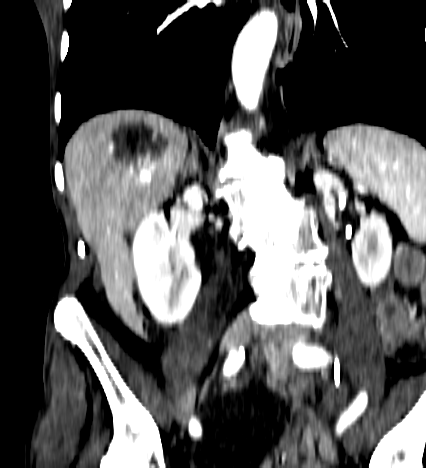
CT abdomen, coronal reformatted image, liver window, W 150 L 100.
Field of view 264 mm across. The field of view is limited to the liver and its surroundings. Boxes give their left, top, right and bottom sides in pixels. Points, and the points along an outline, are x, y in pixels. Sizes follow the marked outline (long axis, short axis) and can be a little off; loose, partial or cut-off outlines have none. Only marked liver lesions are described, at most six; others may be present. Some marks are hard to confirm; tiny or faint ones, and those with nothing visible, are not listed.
Description: This plane shows a hypoattenuating mass in the right lobe, about 3.4 x 2.8 cm. It measures about 55 HU against about 115 HU in the liver around it. It is heterogeneous, ranging from about 25 to 90 HU. Its edge follows (126, 121) (143, 121) (144, 125) (148, 125) (148, 128) (152, 129) (155, 137) (164, 137) (164, 152) (161, 153) (161, 156) (157, 157) (157, 161) (139, 161) (138, 165) (122, 165) (121, 161) (114, 161) (114, 145) (112, 140) (114, 129) (118, 129) (119, 125) (125, 125).
IMPRESSION: Hypoattenuating mass in the right lobe, 3.4 cm on this plane.